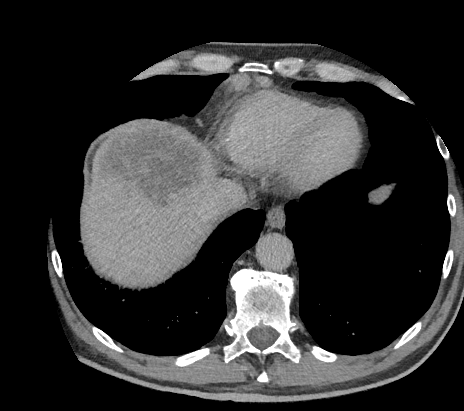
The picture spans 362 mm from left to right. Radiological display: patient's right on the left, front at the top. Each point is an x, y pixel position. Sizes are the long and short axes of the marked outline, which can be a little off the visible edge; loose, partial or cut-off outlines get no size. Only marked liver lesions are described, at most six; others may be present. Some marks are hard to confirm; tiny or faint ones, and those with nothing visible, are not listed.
Abdominal CT, axial image, abdominal window (level 50, width 400 HU).
Findings: Large ovoid hypoattenuating mass lesion mainly in the right lobe. It is larger on the slices below. Its attenuation is about 50 HU; the adjacent liver is about 85 HU. Position: (163, 167).
Conclusion: Large ovoid hypoattenuating mass lesion mainly in the right lobe on this slice.